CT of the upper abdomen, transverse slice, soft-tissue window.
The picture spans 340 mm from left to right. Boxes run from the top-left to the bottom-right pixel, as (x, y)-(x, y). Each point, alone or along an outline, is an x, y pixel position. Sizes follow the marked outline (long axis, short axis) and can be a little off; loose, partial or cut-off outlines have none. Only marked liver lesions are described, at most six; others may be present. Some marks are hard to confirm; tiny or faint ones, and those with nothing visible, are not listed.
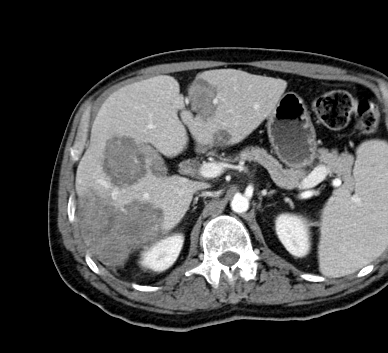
This slice shows five marked areas, which belong to three liver lesions. (1a) Large hypoattenuating part in the right liver lobe, at (110, 231). (1b) 46 x 41 mm hypoattenuating part in the right lobe, within (102, 136)-(146, 187). (1c) 38 x 25 mm oval hypoattenuating part in the left lobe, subcapsular, within (189, 78)-(216, 120). (2) 17 x 14 mm hypoattenuating focal lesion in the left lobe, within (213, 130)-(231, 145). (3) Hypoattenuating lesion in the right lobe, at (157, 168). Part 1a measures about 65 HU against about 125 HU in the liver around it.